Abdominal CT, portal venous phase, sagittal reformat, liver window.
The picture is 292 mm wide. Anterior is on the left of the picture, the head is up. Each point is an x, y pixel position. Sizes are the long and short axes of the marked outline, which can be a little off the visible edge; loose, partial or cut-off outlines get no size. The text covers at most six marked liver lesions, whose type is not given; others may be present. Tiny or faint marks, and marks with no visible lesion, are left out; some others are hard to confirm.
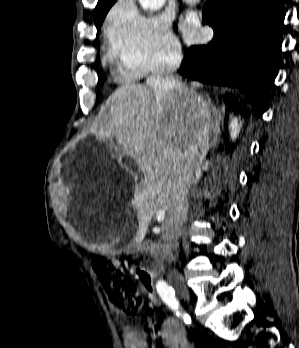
On this image: This plane shows two marked liver lesions. (1) 11.7 x 9.0 cm hypoattenuating, poorly enhancing lesion mostly in the left hepatic lobe, at (96, 182). (2) Mildly hypoattenuating mass in the liver, at (180, 123). This plane passes near its edge. Lesion 1 measures about 40 HU against about 100 HU in the liver around it.
Summary: Multiple liver lesions, up to 11.7 cm here.